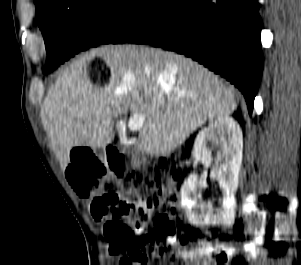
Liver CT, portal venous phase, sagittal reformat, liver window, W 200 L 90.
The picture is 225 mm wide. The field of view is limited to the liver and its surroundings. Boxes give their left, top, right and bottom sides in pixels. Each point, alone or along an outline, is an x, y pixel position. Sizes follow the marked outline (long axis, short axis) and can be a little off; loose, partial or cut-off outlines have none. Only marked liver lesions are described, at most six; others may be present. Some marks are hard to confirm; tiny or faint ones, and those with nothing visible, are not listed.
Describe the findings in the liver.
Oval hypoattenuating lesion in the liver, about 24 by 17 mm.
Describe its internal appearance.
Its attenuation is about 10 HU; the adjacent liver is about 105 HU. It is well defined.
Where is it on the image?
Location on the image: left=88, top=57, right=109, bottom=86.